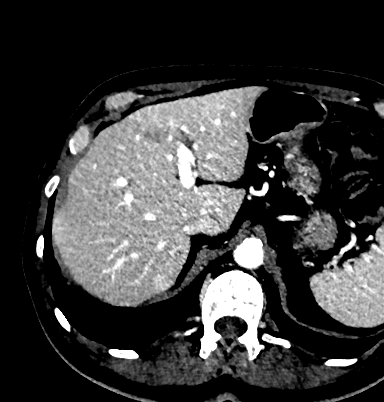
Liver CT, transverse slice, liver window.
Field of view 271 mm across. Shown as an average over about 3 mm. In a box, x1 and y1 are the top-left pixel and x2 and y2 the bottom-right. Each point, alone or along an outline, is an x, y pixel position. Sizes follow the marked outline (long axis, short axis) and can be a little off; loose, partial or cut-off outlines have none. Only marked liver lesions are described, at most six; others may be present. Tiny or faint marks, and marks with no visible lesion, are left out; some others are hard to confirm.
Findings: A hypoattenuating lesion is seen in the liver. Its attenuation is about 95 HU; the adjacent liver is about 120 HU. Position: (157, 135).
Summary: Hypoattenuating lesion in the liver.